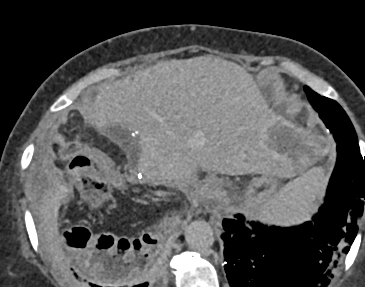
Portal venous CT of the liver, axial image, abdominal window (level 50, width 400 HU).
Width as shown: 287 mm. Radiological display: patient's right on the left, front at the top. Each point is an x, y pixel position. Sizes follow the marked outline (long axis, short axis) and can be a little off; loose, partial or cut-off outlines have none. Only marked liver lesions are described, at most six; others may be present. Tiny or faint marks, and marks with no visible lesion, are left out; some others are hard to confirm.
On this image: Hypoattenuating, poorly enhancing mass in the liver, about 4.6 x 2.7 cm. Its attenuation is about 45 HU; the adjacent liver is about 80 HU.
Summary: Hypoattenuating, poorly enhancing mass in the liver, up to 4.6 cm here.